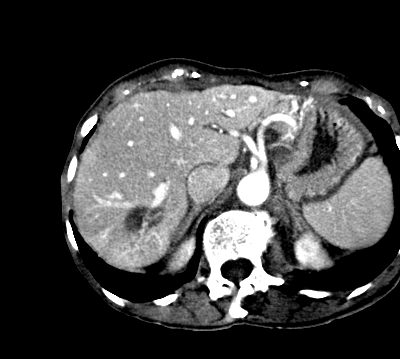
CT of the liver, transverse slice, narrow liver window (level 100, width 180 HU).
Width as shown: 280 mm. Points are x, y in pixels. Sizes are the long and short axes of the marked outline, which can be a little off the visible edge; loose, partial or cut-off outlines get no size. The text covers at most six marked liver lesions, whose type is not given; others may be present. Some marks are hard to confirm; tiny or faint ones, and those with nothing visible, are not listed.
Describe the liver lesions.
This slice shows a hypoattenuating focal lesion in the right hepatic lobe, about 26 x 16 mm.
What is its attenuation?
It is hypoattenuating to the liver parenchyma by about 60 HU (65 versus 125 HU). It is heterogeneous, ranging from about 40 to 110 HU.